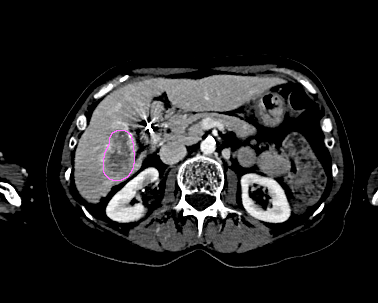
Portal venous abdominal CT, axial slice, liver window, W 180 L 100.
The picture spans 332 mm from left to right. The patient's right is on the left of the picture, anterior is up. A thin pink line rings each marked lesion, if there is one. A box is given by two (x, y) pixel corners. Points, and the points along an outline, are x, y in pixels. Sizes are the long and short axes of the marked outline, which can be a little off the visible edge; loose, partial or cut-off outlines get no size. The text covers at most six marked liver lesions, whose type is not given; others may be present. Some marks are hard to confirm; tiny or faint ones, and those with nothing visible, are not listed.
{"findings": "There is an oval hypoattenuating mass lesion in the right hepatic lobe, measuring about 44 by 26 mm.", "appearance": "Its attenuation is about 90 HU; the adjacent liver is about 110 HU.", "impression": "Oval hypoattenuating mass lesion, 4.4 cm, in the right hepatic lobe."}